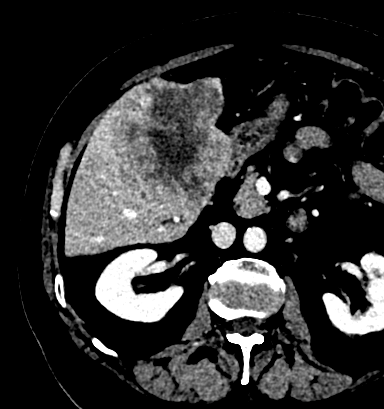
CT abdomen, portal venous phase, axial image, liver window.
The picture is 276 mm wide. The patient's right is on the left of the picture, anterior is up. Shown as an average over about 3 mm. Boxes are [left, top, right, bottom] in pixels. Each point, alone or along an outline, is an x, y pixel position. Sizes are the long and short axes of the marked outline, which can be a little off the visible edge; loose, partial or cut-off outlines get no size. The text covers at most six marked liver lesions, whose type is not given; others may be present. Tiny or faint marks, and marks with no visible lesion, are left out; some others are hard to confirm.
{"findings": "This slice shows a large hypoattenuating mass lesion in the liver.", "appearance": "It measures about 60 HU against about 100 HU in the liver around it. It is partially enhancing, ranging from about 25 to 95 HU.", "position": "(167, 146).", "impression": "Large hypoattenuating mass lesion in the liver on this slice."}